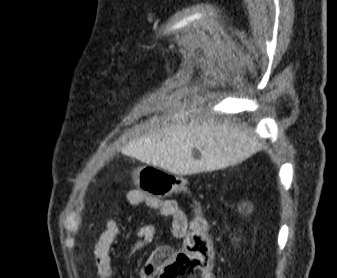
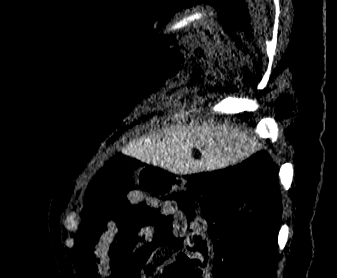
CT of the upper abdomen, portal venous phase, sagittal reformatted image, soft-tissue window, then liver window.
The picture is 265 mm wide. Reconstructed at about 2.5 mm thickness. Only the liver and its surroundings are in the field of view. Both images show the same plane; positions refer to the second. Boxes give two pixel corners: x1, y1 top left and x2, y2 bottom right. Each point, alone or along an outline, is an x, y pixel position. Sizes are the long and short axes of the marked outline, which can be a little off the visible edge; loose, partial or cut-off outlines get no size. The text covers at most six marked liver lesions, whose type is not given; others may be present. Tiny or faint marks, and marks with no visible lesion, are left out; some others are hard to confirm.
On this image: There is a hypoattenuating lesion in the liver, measuring about 11 by 8 mm. It is hypoattenuating to the liver parenchyma by about 100 HU (15 versus 115 HU). It is well circumscribed. Outline: 192,148 197,148 199,150 201,153 201,158 195,159 191,156.
Impression: Hypoattenuating lesion, 1.1 cm, in the liver.